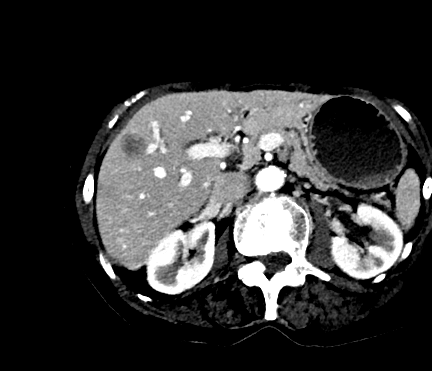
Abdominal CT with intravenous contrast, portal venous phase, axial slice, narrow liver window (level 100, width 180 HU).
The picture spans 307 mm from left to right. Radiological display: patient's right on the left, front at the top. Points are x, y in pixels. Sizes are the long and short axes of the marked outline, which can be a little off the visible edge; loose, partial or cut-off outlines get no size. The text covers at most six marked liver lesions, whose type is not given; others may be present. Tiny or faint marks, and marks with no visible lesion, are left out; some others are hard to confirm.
FINDINGS: A rounded hypoattenuating lesion is seen in the right lobe; it measures about 20 by 17 mm on this slice. It is hypoattenuating to the liver parenchyma by about 35 HU (85 versus 120 HU).
Impression: Rounded hypoattenuating lesion in the right lobe, 2.0 cm on this slice.